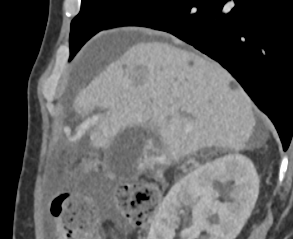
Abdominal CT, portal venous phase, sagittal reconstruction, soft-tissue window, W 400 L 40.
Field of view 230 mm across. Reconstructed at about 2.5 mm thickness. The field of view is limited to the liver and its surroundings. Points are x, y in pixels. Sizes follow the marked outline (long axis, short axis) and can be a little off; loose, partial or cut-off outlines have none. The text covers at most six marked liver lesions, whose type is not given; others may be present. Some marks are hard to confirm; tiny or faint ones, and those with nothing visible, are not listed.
Findings: Three focal liver lesions are marked on this plane. (1) Hypoattenuating lesion, 2.2 x 1.8 cm, in the right liver lobe, at (138, 73). (2) Hypoattenuating lesion, 0.8 x 0.6 cm, in the right liver lobe, toward the back, subcapsular, at (232, 85). (3) Hypoattenuating focal lesion in the right liver lobe, at (191, 63). Only its margin lies in this plane. At this size, lesions 2 and 3 are too small to characterize. Lesion 1 is hypoattenuating to the liver parenchyma by about 25 HU (65 versus 90 HU).
Summary: Three liver lesions in the right lobe, the largest 2.2 cm on this plane. All are hypoattenuating to the liver.